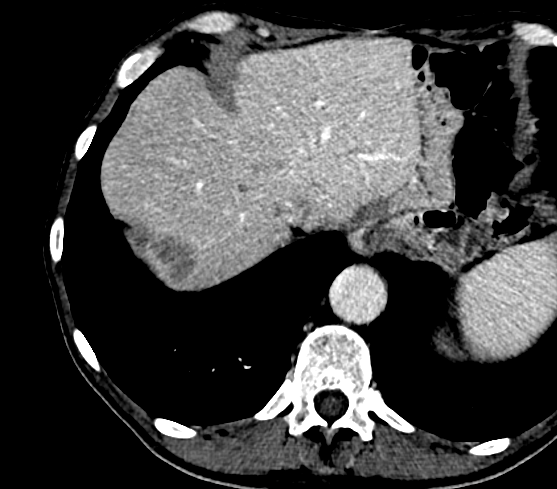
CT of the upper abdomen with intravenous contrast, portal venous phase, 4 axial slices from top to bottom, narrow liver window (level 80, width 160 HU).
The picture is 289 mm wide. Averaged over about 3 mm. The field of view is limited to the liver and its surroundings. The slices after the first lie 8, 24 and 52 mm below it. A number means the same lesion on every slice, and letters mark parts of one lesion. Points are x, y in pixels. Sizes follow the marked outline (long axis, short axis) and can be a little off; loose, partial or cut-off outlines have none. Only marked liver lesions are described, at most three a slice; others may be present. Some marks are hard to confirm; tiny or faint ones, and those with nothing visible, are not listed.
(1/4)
(1) Rounded hypoattenuating lesion in the right liver lobe, subcapsular, about 26 by 23 mm. Its attenuation is about 70 HU; the adjacent liver is about 95 HU.
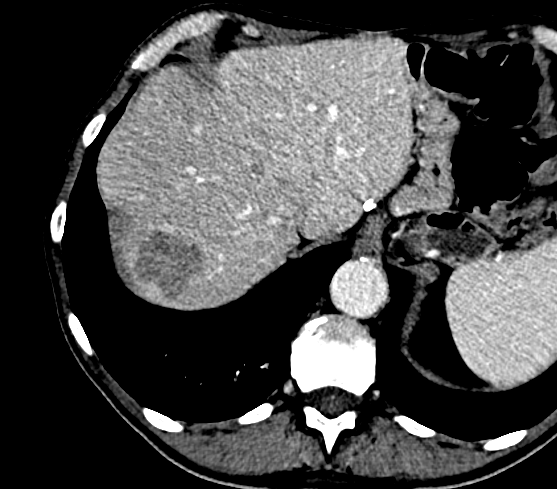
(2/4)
(1) Rounded hypoattenuating mass lesion in the right liver lobe, about 37 by 36 mm. It measures about 70 HU against about 90 HU in the liver around it.
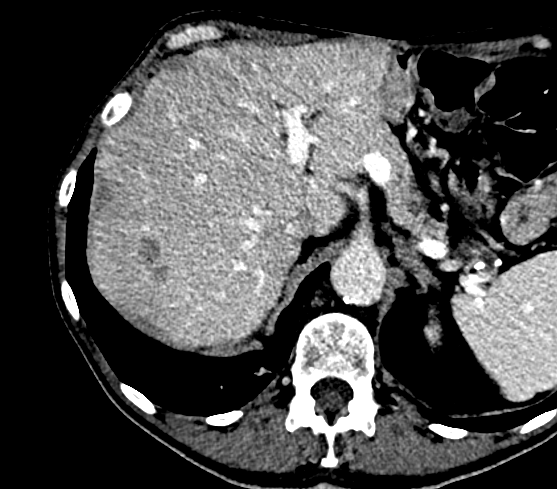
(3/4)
(1) Hypoattenuating lesion in the right lobe. It is larger on the slices above. It is hypoattenuating to the liver parenchyma by about 30 HU (70 versus 100 HU). Location on the image: (150, 252).
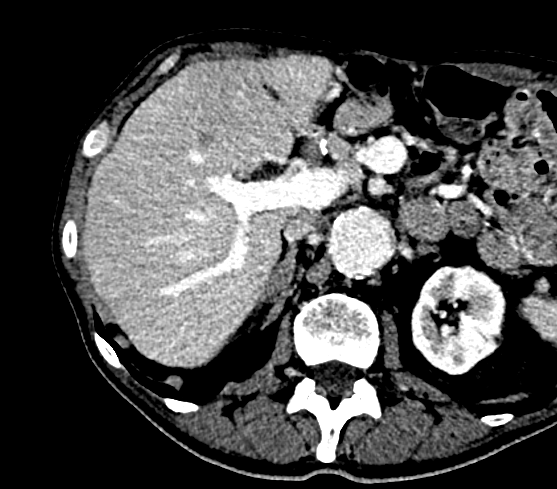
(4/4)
(2) A hypoattenuating focal lesion is seen in the liver. Position: (205, 138).
Impression: Two liver lesions are marked in the scan. The largest is 3.7 x 3.5 x 3.1 cm in extent (transverse x anteroposterior x craniocaudal), about 16 mL.